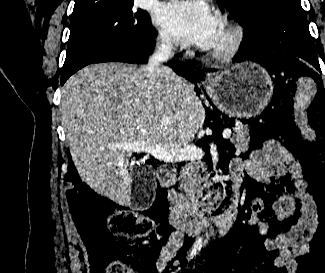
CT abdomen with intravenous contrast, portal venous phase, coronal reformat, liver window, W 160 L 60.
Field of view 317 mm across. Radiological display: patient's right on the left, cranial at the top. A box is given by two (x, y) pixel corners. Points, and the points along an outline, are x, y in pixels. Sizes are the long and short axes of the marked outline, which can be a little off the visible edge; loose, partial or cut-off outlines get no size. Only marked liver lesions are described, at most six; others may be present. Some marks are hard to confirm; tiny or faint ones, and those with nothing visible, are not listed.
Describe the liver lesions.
This plane shows a faintly hypoattenuating lesion in the right liver lobe.
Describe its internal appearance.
It is hypoattenuating to the liver parenchyma by about 15 HU (55 versus 70 HU).
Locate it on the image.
It lies at (114, 95).